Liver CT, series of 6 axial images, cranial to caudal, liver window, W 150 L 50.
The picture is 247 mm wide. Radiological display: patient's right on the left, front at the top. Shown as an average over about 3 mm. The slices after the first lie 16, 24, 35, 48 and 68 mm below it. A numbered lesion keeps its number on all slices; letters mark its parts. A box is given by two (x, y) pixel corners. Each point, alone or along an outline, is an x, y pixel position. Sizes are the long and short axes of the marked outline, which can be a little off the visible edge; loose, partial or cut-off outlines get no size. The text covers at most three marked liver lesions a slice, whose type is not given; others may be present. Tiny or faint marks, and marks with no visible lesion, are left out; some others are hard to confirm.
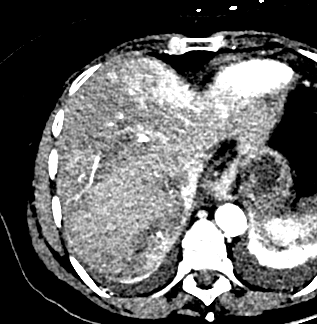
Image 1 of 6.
(1) There is a large almost isoattenuating mass lesion mainly in the right lobe. It measures about 70 HU against about 65 HU in the liver around it. It lies at (127, 196).
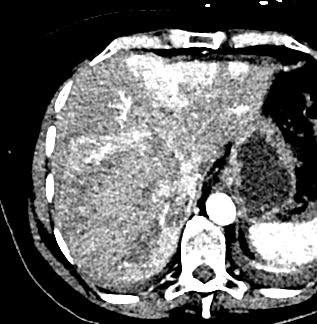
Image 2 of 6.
(1) Large heterogeneous lesion mostly in the right hepatic lobe. Position: (122, 206).
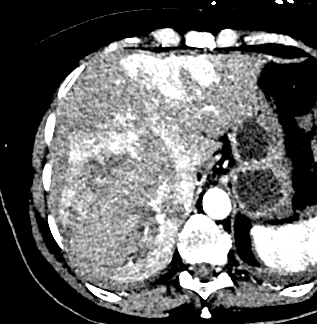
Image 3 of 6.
This slice shows at least two marked liver lesions. (1) Large mildly hypoattenuating lesion, mostly in the right hepatic lobe, at (115, 228). (2) 14 by 8 mm lesion in the left hepatic lobe, within (180, 70)-(191, 87). Lesion 1's attenuation is about 70 HU; the adjacent liver is about 85 HU. It is heterogeneous, ranging from about 40 to 100 HU.
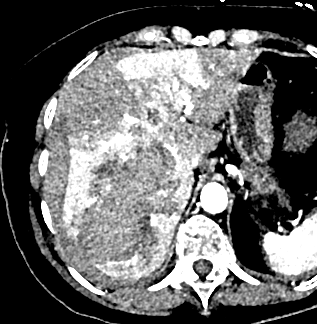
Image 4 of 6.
At least two marked liver lesions are seen on this slice. (1) 105 by 63 mm hypoattenuating lesion mainly in the right lobe, within (77, 143)-(176, 262). (3) Hypoattenuating lesion, 13 by 11 mm, in the liver, within (147, 109)-(160, 124). Lesion 1's attenuation is about 70 HU; the adjacent liver is about 100 HU.
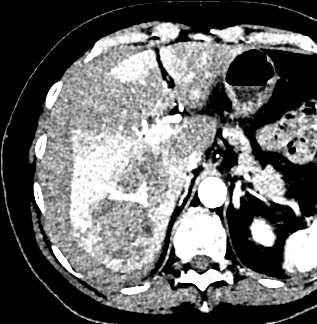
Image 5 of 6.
(1) A large heterogeneous mass is seen mostly in the right hepatic lobe. It lies at (121, 230).
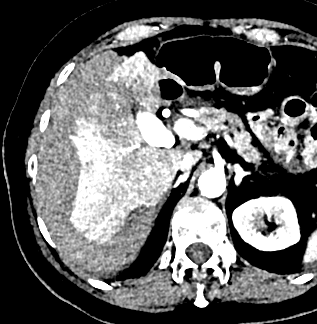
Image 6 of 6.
(4) A lesion is seen in the liver. Location on the image: (121, 131).
Summary: These slices show four marked liver lesions in both lobes.